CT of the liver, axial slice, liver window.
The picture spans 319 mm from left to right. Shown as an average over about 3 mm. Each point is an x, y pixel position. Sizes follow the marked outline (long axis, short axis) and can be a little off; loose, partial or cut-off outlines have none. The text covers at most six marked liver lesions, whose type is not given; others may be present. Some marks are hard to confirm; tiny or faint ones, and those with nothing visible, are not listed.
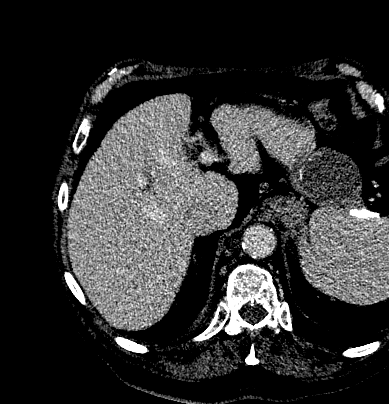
Findings: Hypoattenuating lesion in the left liver lobe, about 60 x 47 mm. It measures about 45 HU against about 100 HU in the liver around it.
Conclusion: Hypoattenuating lesion, 6.0 cm, in the left liver lobe.